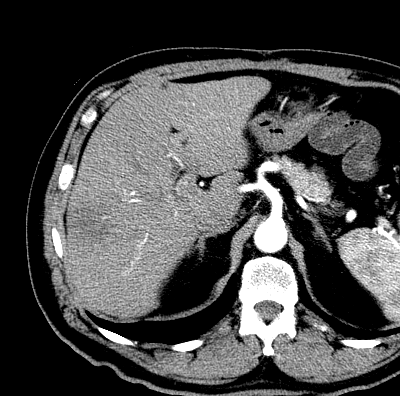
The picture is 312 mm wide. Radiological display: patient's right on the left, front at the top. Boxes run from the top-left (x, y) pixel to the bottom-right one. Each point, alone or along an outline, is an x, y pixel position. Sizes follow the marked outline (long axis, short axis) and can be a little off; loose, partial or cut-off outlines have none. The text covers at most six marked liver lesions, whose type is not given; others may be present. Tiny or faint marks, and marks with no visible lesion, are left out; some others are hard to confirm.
Liver CT, axial slice, narrow liver window (level 40, width 200 HU).
FINDINGS: At least two marked liver lesions are seen on this slice. (1) Slightly hypoattenuating lesion, in the right liver lobe, at (91, 223). (2) Hypoattenuating lesion, in the liver, at (164, 86). Lesion 1 is hypoattenuating to the liver parenchyma by about 15 HU (45 versus 60 HU).
IMPRESSION: Multiple liver lesions.